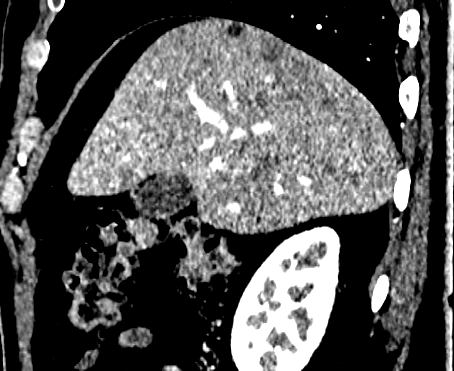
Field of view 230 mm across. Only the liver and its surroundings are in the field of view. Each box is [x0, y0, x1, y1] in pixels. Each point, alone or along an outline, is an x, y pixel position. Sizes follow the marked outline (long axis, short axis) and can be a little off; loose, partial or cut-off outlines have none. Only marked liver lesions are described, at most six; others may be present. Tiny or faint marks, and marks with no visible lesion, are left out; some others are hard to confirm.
CT of the upper abdomen, sagittal reconstruction, liver window, W 200 L 80.
Two marked liver lesions are seen on this plane. (1) Hypoattenuating lesion, 12 by 10 mm, in the right hepatic lobe, outline 265,41 277,41 281,45 281,54 276,60 265,60 261,56 260,49. (2) 8 mm hypoattenuating lesion in the right hepatic lobe, subcapsular, outline 231,24 242,26 242,31 237,37 231,37 228,33 228,28. Lesion 2 is too small to characterize. Lesion 1 measures about 60 HU against about 95 HU in the liver around it.